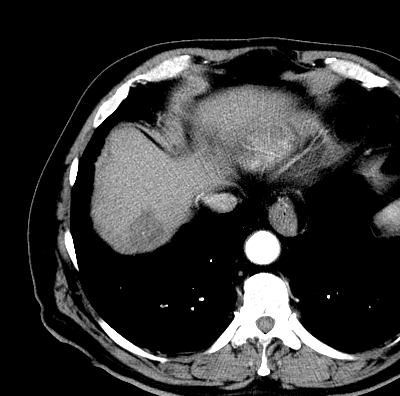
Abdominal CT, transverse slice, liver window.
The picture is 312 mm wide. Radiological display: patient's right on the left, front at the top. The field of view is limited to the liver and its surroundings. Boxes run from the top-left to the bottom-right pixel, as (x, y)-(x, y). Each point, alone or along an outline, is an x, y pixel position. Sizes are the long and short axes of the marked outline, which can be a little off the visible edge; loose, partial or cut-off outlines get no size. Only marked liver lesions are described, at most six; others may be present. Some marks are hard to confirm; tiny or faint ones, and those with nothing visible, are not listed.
This slice shows a rounded hypoattenuating lesion in the right liver lobe, about 26 x 25 mm. It is hypoattenuating to the liver parenchyma by about 20 HU (40 versus 60 HU). It lies within (130, 210)-(162, 241).